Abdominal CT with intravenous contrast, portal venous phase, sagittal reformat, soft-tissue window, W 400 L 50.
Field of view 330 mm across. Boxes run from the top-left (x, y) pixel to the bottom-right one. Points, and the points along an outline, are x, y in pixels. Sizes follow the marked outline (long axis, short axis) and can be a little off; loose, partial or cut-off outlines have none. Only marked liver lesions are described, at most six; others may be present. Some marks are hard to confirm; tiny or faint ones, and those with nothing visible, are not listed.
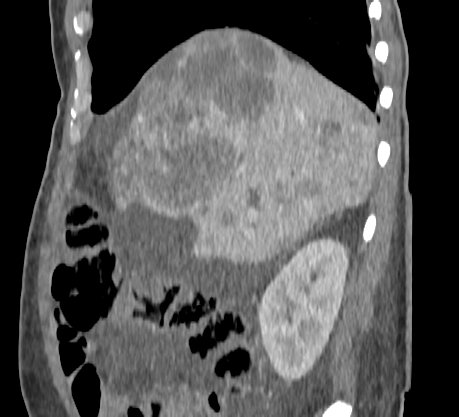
At least six marked liver lesions are seen on this plane. (1) Large lobulated hypoattenuating lesion in the liver, abutting the liver capsule, at (185, 172). (2) Hypoattenuating lesion, in the right lobe, posteriorly, at (304, 190). (3) 1.8 x 1.5 cm hypoattenuating, poorly enhancing focal lesion in the right hepatic lobe, toward the back, within (320, 120) to (340, 141). (4) Hypoattenuating lesion, 1.3 x 1.0 cm, in the right liver lobe, toward the back, subcapsular, within (354, 109) to (369, 121). (5) Round hypoattenuating focal lesion, 1.2 x 1.0 cm, in the right liver lobe, within (219, 211) to (233, 224). (6) Hypoattenuating lesion in the right hepatic lobe, at (281, 246). Only its margin lies in this plane. Lesion 1 is hypoattenuating to the liver parenchyma by about 45 HU (55 versus 100 HU). It is partially enhancing, ranging from about 30 to 90 HU. Its outline is notched, as when neighboring lesions touch.